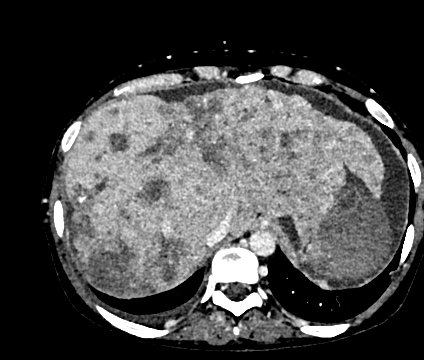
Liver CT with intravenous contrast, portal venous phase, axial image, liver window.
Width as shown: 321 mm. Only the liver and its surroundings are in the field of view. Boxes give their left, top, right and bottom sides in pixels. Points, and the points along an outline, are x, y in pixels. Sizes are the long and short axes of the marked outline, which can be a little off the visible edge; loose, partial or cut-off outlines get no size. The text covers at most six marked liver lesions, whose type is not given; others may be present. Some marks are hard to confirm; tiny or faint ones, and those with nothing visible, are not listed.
FINDINGS: This slice shows at least ten marked areas, which belong to at least five liver lesions. (1a) Large slightly hypoattenuating part, mainly in the left lobe, at (274, 156). (1b) Large hypoattenuating, poorly enhancing part in the right hepatic lobe, abutting the liver capsule, at (119, 269). (1c) Hypoattenuating part mainly in the right lobe, at (155, 191). (1d) Hypoattenuating part, in the right liver lobe, at (83, 198). (2) Poorly enhancing, hypoattenuating lesion, 1.7 x 1.6 cm, in the right lobe, outline (113, 133) (124, 133) (127, 135) (129, 144) (125, 150) (114, 151) (110, 147) (109, 136). (1e) Hypoattenuating, poorly enhancing part in the right hepatic lobe, at (83, 226). Part 1a measures about 80 HU against about 95 HU in the liver around it. It shows heterogeneous contrast enhancement, from about 50 to 105 HU. It could be a cluster of lesions or two adjacent lesions that have merged.
Summary: Multiple liver lesions in both lobes. All are hypoattenuating to the liver.